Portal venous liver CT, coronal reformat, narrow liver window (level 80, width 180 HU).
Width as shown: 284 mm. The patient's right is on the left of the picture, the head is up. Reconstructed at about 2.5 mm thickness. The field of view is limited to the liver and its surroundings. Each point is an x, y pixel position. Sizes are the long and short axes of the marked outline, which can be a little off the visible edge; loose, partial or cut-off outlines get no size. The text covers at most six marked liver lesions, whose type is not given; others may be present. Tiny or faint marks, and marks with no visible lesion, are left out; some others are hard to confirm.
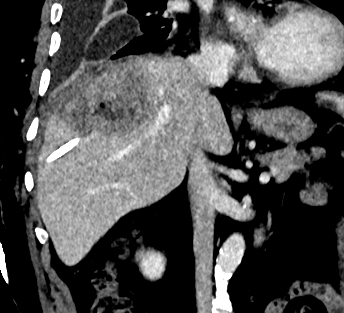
On this image: There is an ovoid hypoattenuating mass in the right lobe, measuring about 85 by 64 mm. Its attenuation is about 70 HU; the adjacent liver is about 105 HU.
Conclusion: Ovoid hypoattenuating mass, 8.5 cm, in the right lobe.